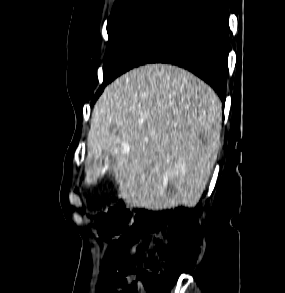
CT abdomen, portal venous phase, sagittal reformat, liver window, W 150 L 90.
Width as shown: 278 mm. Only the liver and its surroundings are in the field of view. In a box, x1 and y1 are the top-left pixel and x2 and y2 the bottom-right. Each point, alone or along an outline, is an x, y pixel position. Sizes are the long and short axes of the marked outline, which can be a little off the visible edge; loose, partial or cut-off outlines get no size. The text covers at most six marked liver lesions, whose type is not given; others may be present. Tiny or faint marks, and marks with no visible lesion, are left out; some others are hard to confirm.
On this image: This plane shows at least two marked liver lesions. (1) Hypoattenuating lesion, 15 by 12 mm, in the right lobe, within x1=165 y1=184 x2=176 y2=198. (2) 13 by 8 mm ovoid hypoattenuating lesion in the right lobe, toward the back, within x1=198 y1=133 x2=208 y2=144. Lesion 1 is hypoattenuating to the liver parenchyma by about 20 HU (85 versus 105 HU).
IMPRESSION: Multiple liver lesions in the right lobe, up to 1.5 cm here.